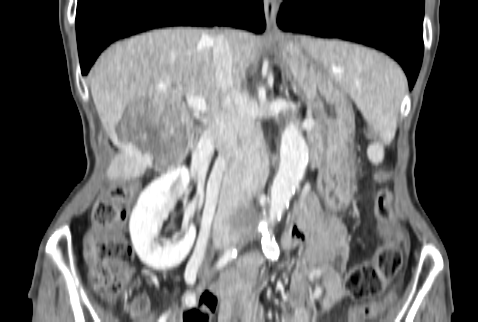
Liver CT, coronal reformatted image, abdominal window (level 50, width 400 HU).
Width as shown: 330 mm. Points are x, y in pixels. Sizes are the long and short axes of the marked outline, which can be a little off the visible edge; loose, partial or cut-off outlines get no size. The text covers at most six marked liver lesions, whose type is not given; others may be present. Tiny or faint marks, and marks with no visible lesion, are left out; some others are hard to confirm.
Description: Rounded hypoattenuating lesion in the right hepatic lobe, about 5.4 x 4.6 cm. Its attenuation is about 85 HU; the adjacent liver is about 135 HU. Its attenuation is heterogeneous, from about 50 to 120 HU.
Summary: Rounded hypoattenuating lesion in the right hepatic lobe, 5.4 cm on this plane.